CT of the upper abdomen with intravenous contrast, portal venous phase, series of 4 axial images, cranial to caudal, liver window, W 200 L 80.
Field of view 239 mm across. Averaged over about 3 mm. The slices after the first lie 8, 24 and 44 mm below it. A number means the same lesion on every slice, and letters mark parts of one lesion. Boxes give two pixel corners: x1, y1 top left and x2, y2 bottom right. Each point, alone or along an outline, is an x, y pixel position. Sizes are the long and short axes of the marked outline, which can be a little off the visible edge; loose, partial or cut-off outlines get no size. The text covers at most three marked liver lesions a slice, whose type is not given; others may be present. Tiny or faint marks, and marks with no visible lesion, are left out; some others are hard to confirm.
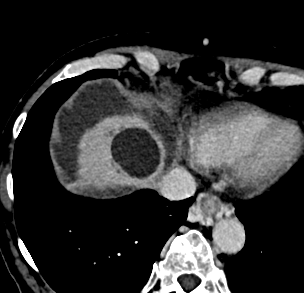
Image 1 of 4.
(1) This slice shows a rounded hypoattenuating focal lesion in the liver, about 4.1 x 3.4 cm. It measures about 10 HU against about 90 HU in the liver around it. It is well defined. Position: x1=112 y1=128 x2=159 y2=177.
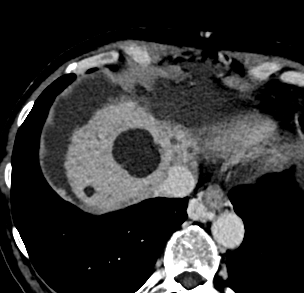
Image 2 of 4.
This slice shows four marked areas, which belong to three liver lesions. (1) Rounded hypoattenuating lesion, 3.9 x 3.3 cm, in the liver, within x1=113 y1=129 x2=159 y2=176. (2) Hypoattenuating lesion, 0.9 cm, in the right lobe, within x1=84 y1=186 x2=94 y2=196. (3a) Hypoattenuating part in the left liver lobe, at (174, 141). This slice passes near its upper end. At this size, lesion 2 is too small to characterize. Lesion 1 is hypoattenuating to the liver parenchyma by about 85 HU (10 versus 95 HU). It is well circumscribed.
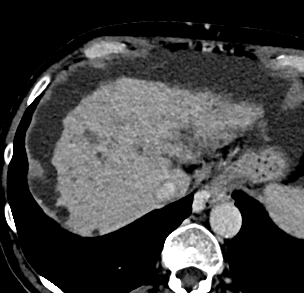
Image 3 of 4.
Four marked liver lesions are seen on this slice. (3) Hypoattenuating mass mainly in the left lobe, at (185, 138). (4) 1.5 x 1.0 cm oval hypoattenuating, poorly enhancing focal lesion in the right hepatic lobe, within x1=84 y1=129 x2=100 y2=144. (5) 1.3 x 1.1 cm rounded hypoattenuating lesion in the right lobe, toward the back, within x1=55 y1=206 x2=68 y2=221. Lesion 3 measures about 60 HU against about 85 HU in the liver around it.
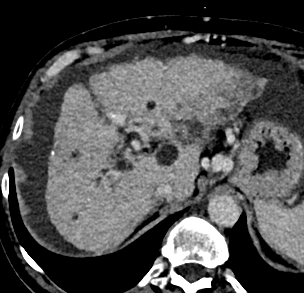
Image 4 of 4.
This slice shows at least four marked liver lesions. (3) Large hypoattenuating lesion, mainly in the left lobe, at (193, 129). (6) 0.8 cm hypoattenuating lesion in the liver, within x1=146 y1=101 x2=155 y2=109. (7) Hypoattenuating lesion in the left lobe, at (254, 90). At this size, lesion 6 is too small to characterize. Lesion 3's attenuation is about 45 HU; the adjacent liver is about 90 HU. It enhances only in part, measuring from about 5 to 75 HU.
Impression: More than 15 liver lesions are marked in the scan in both lobes.